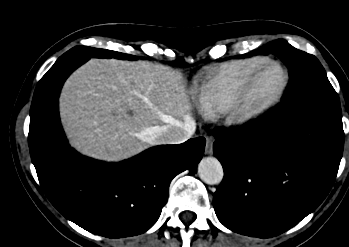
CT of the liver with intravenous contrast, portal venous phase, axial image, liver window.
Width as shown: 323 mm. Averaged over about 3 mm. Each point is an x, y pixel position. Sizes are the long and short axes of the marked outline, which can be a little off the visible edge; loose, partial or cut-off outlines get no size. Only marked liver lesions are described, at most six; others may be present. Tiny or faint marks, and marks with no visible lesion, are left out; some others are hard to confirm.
{"findings": "Hypoattenuating lesion in the liver, about 6 mm. At this size it is too small to characterize.", "position": "(129, 112).", "impression": "Hypoattenuating lesion, 6 mm, in the liver."}